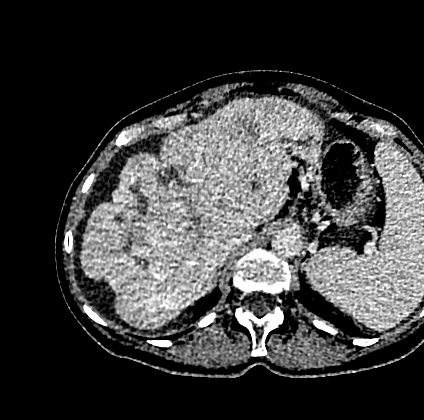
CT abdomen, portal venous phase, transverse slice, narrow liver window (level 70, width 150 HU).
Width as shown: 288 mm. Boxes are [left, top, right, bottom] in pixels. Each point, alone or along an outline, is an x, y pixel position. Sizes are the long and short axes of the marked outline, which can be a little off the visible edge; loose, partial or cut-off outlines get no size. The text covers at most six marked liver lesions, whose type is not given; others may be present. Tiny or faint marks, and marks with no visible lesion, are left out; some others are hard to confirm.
This slice shows at least four marked areas, which belong to at least three liver lesions. (1a) Large hypoattenuating part, mainly in the right lobe, at (162, 183). (2) Hypoattenuating lesion in the left liver lobe, at (247, 129). (1b) Hypoattenuating part in the right lobe, at (187, 204). (3) 10 by 7 mm oval poorly enhancing, hypoattenuating focal lesion in the right lobe, outline 136,257 145,259 147,261 147,266 145,268 139,267 135,262. Part 1a is hypoattenuating to the liver parenchyma by about 20 HU (75 versus 95 HU). It enhances only in part, measuring from about 30 to 105 HU. It could be a cluster of lesions or two adjacent lesions that have merged.